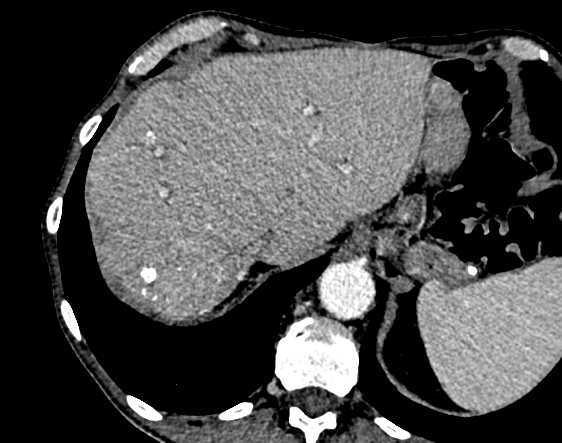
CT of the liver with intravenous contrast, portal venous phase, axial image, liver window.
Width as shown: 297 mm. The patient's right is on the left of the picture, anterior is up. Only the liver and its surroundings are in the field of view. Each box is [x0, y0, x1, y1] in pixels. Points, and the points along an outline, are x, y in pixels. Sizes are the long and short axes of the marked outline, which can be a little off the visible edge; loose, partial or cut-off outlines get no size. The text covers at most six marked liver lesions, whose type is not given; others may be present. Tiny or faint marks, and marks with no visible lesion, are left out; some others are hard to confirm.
Description: There is a hyperattenuating lesion in the right liver lobe. A markedly hyperattenuating focus of over 500 HU lies within it at (152, 272). It lies at (148, 272).
Impression: Hyperattenuating lesion in the right liver lobe.